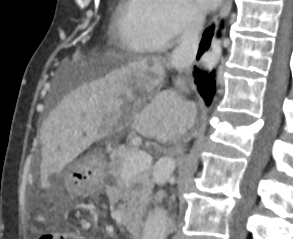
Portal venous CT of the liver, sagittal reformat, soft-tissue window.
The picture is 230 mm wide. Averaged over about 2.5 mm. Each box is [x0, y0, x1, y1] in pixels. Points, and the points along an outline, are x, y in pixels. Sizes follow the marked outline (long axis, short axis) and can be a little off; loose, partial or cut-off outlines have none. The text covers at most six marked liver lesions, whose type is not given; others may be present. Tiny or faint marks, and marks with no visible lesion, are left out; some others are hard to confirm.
Findings: Three focal liver lesions are marked on this plane. (1) Large lobulated hypoattenuating lesion mainly in the left lobe, at (138, 85). (2) 9 mm hypoattenuating lesion in the left liver lobe, within [48, 173, 57, 182]. (3) Hypoattenuating focal lesion in the left hepatic lobe, at (83, 115). Lesion 1 is hypoattenuating to the liver parenchyma by about 35 HU (50 versus 85 HU). It enhances only in part, measuring from about 25 to 80 HU. Its outline is notched, as when neighboring lesions touch.
Impression: Three liver lesions in the left lobe on this plane. All are hypoattenuating to the liver.